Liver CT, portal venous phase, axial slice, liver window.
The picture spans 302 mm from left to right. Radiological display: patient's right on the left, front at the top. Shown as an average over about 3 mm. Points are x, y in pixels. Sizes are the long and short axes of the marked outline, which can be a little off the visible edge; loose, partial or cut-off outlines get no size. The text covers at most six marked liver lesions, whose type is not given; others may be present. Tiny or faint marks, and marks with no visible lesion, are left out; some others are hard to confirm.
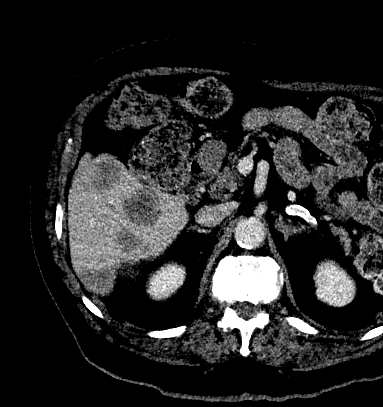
This slice shows four marked areas, which belong to three liver lesions. (1a) Rounded poorly enhancing, hypoattenuating part, in the right liver lobe, at (142, 209). This slice passes near its lower end. (2) Hypoattenuating lesion, in the right hepatic lobe, abutting the liver capsule, at (101, 174). (3) Oval hypoattenuating lesion, 28 x 21 mm, in the right liver lobe, toward the back, subcapsular, at (98, 280). (1b) Hypoattenuating part in the right liver lobe, at (128, 241). It is larger on the slices above. Part 1a's attenuation is about 50 HU; the adjacent liver is about 95 HU.